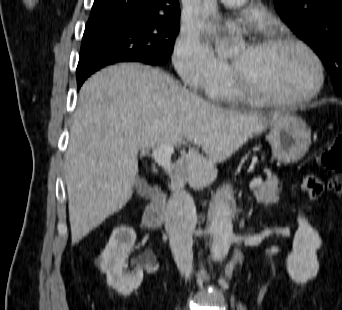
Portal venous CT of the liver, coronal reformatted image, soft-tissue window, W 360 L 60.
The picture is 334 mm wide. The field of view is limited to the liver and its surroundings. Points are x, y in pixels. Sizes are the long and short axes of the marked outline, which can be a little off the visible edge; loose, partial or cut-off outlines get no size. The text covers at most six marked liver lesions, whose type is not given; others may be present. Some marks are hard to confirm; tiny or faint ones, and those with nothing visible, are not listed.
FINDINGS: Poorly enhancing, hypoattenuating lesion in the left hepatic lobe. It is hypoattenuating to the liver parenchyma by about 40 HU (35 versus 75 HU). Position: (265, 116).
Summary: Poorly enhancing, hypoattenuating lesion in the left hepatic lobe.